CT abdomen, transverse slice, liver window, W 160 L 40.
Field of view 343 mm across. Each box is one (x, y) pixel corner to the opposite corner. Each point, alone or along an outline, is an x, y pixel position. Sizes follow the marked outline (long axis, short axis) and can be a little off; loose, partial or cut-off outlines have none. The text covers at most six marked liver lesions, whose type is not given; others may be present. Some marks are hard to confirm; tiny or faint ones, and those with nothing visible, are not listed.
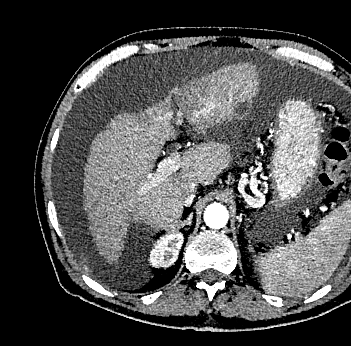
- Findings: This slice shows a hypoattenuating focal lesion in the left hepatic lobe. It is larger on the slices above.
- Appearance: Its attenuation is about 20 HU; the adjacent liver is about 50 HU.
- Position: (241, 104).
- Impression: Hypoattenuating focal lesion in the left hepatic lobe on this slice.